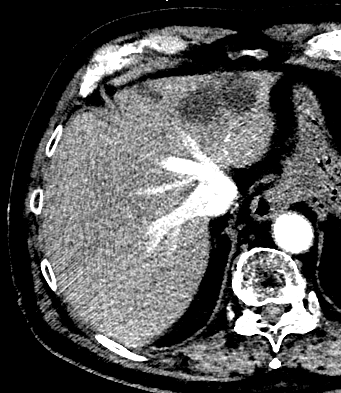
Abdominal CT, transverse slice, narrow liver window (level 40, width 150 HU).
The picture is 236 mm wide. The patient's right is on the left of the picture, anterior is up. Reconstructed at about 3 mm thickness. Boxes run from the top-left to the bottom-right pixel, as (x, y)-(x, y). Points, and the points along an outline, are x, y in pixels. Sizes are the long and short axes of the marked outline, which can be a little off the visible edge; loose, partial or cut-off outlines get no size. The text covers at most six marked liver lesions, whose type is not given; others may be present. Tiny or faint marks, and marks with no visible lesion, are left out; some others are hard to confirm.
On this image: Two marked liver lesions are seen on this slice. (1) Lobulated hypoattenuating lesion mostly in the left hepatic lobe, 5.6 x 2.7 cm overall, outline (223, 74) (234, 74) (241, 80) (244, 78) (249, 79) (249, 88) (255, 96) (255, 104) (251, 109) (247, 111) (234, 111) (230, 109) (221, 98) (218, 110) (207, 119) (191, 120) (182, 118) (177, 114) (176, 104) (182, 96) (192, 91) (206, 87) (216, 88) (217, 80). (2) Hypoattenuating lesion, 1.6 x 0.8 cm, in the liver, outline (142, 84) (147, 84) (160, 97) (154, 98) (140, 92) (139, 87). Lesion 1 is hypoattenuating to the liver parenchyma by about 40 HU (10 versus 50 HU). It may consist of adjoining lesions.
Impression: Two liver lesions, the largest 5.6 cm on this slice.